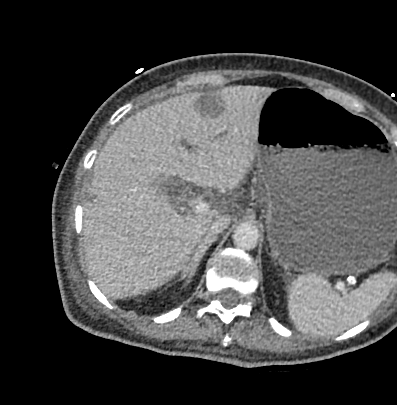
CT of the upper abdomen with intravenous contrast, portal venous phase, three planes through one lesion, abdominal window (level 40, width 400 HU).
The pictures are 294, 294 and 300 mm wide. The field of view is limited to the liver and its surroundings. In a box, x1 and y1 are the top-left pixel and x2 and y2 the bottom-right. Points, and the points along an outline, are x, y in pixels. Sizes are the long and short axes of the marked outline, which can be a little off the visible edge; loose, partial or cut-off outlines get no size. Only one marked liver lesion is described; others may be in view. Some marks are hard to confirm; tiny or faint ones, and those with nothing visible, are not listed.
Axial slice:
There is a round hypoattenuating lesion in the left hepatic lobe, measuring about 24 x 22 mm. It measures about 35 HU against about 95 HU in the liver around it. Its margin is well defined. Position: x1=195 y1=87 x2=224 y2=117.
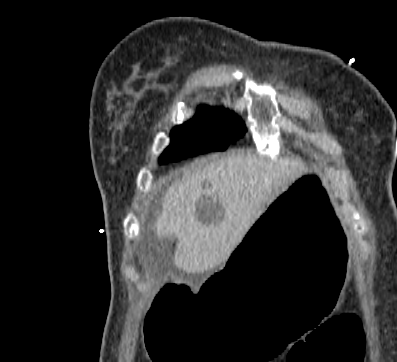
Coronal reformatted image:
26 x 22 mm. It lies within x1=195 y1=195 x2=224 y2=226.
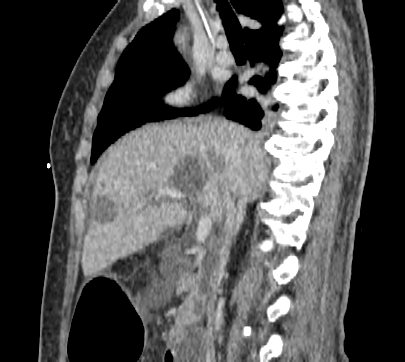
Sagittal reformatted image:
24 x 22 mm. Location on the image: x1=87 y1=195 x2=117 y2=223.
Impression: The lesion is 2.3 x 2.3 x 2.4 cm in extent (transverse x anteroposterior x craniocaudal), about 6.1 mL.